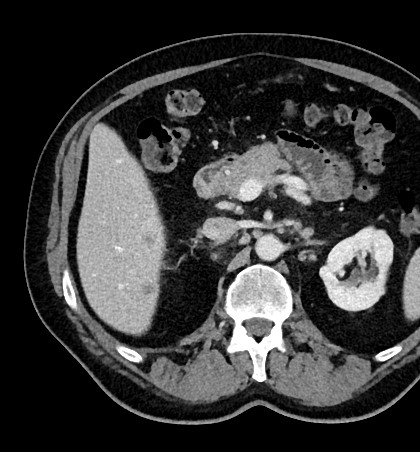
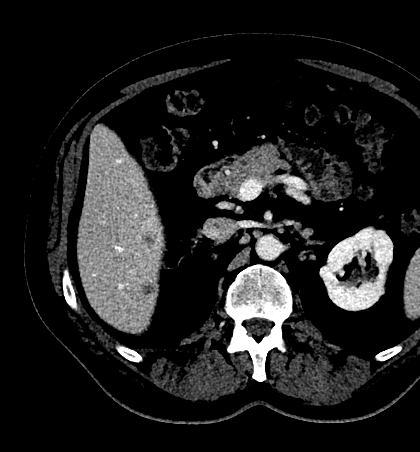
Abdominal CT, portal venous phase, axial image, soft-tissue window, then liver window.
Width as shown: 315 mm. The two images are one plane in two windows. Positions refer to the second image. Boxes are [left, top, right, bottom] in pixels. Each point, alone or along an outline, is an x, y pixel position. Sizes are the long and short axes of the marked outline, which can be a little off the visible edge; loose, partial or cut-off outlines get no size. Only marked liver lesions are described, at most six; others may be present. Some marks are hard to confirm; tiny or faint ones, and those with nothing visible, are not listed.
Description: Two marked liver lesions are seen on this slice. (1) Hypoattenuating lesion, 0.9 cm, in the right liver lobe, outline 146,284 150,284 153,286 153,291 151,293 144,293 143,287. (2) Hypoattenuating lesion, 0.9 x 0.7 cm, in the right lobe, outline 146,234 149,234 153,237 154,240 152,243 147,243 143,240 143,236. Lesion 2 is too small to characterize.
IMPRESSION: Two liver lesions in the right lobe, the largest 9 mm on this slice.